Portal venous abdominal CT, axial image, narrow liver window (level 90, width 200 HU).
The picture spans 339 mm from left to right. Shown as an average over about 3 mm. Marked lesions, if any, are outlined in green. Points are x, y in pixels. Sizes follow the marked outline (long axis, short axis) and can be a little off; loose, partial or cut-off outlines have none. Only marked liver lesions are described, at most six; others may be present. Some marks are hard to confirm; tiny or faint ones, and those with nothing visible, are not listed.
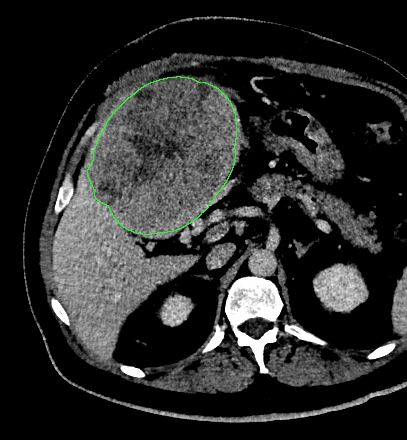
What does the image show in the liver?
A hypoattenuating lesion is seen in the liver; it measures about 138 by 109 mm on this slice.
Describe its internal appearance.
Its attenuation is about 65 HU; the adjacent liver is about 95 HU. It enhances only in part, measuring from about 30 to 90 HU.